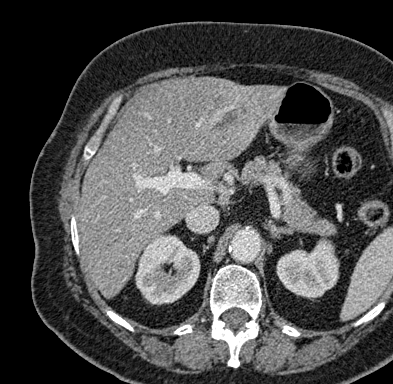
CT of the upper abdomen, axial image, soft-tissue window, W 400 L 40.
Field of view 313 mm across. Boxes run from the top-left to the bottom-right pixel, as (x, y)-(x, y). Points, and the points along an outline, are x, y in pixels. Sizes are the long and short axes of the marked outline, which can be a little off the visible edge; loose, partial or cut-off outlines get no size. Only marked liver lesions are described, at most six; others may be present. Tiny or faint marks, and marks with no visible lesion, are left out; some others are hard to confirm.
{"findings": "Two marked liver lesions are seen on this slice. (1) Lesion in the left hepatic lobe, at (225, 117). (2) Hypoattenuating lesion in the left liver lobe, at (243, 110).", "impression": "Two liver lesions in the left lobe on this slice."}